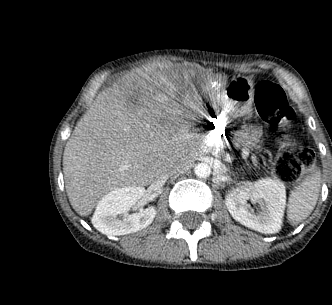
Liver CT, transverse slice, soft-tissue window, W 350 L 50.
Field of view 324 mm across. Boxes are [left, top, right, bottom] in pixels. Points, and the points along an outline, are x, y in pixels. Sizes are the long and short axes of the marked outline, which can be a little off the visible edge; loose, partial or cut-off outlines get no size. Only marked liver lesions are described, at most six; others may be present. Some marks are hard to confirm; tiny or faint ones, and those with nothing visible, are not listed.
FINDINGS: This slice shows two marked areas that join into one lesion outside it. (1a) Hypoattenuating part in the liver, at (136, 92). (1b) Hypoattenuating part, in the left liver lobe, at (182, 86). Part 1a measures about 65 HU against about 85 HU in the liver around it.